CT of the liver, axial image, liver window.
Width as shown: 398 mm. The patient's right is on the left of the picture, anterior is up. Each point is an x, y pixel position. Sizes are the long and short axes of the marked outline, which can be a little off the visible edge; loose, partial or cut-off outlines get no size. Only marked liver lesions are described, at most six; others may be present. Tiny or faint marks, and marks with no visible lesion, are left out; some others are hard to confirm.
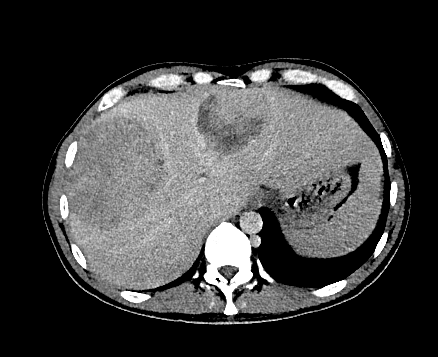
Description: At least two marked liver lesions are seen on this slice. (1) Slightly hypoattenuating lesion, 10.6 x 8.2 cm, mainly in the right lobe, at (118, 164). (2) Large hypoattenuating lesion, in the left liver lobe, at (228, 127). Lesion 1 measures about 65 HU against about 80 HU in the liver around it.
Impression: Multiple liver lesions in both lobes.